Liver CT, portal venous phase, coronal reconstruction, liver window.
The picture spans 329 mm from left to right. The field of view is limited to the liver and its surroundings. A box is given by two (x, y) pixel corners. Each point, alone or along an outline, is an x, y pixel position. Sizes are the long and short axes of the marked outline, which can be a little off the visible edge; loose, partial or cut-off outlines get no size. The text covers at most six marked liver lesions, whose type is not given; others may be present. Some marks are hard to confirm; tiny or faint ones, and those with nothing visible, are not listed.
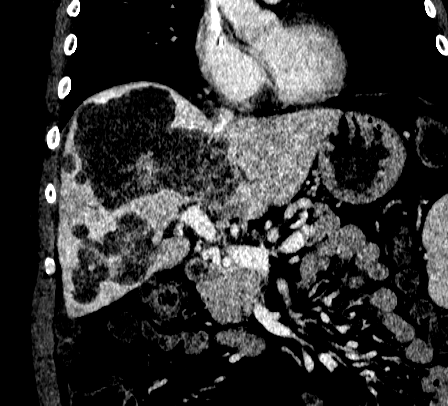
Description: This plane shows two marked areas that join into one lesion outside it. (1a) Large lobulated hypoattenuating part, mainly in the right lobe, at (126, 147). (1b) Hypoattenuating part in the right liver lobe, 77 x 59 mm overall, outline (126, 214) (134, 214) (154, 231) (158, 251) (153, 265) (134, 284) (119, 284) (111, 278) (101, 281) (95, 299) (80, 303) (74, 297) (72, 278) (82, 241) (73, 235) (73, 227) (85, 226) (87, 237) (98, 241) (115, 230) (118, 219). Part 1a is hypoattenuating to the liver parenchyma by about 85 HU (35 versus 120 HU). It is partially enhancing. It may consist of adjoining lesions.